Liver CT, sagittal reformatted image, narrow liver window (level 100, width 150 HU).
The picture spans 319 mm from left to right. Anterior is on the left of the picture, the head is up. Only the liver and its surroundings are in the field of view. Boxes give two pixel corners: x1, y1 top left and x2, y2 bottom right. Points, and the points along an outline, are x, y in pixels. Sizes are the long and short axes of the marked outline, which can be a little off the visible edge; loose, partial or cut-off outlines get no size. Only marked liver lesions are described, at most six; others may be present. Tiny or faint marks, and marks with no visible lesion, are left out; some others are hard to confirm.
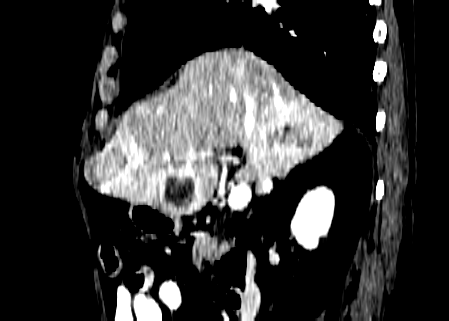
At least two marked liver lesions are seen on this plane. (1) Rounded hypoattenuating lesion, 2.6 x 2.4 cm, in the liver, within x1=165 y1=177 x2=193 y2=206. (2) Hypoattenuating lesion, in the right hepatic lobe, at (292, 135). Lesion 1 measures about 60 HU against about 135 HU in the liver around it. It is heterogeneous, ranging from about 35 to 95 HU. Its margin is well defined.